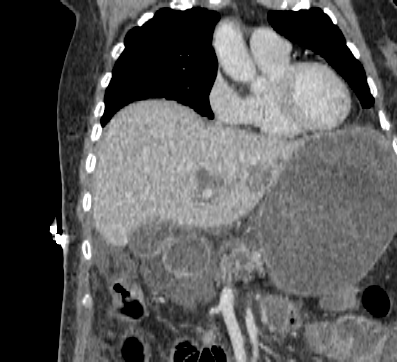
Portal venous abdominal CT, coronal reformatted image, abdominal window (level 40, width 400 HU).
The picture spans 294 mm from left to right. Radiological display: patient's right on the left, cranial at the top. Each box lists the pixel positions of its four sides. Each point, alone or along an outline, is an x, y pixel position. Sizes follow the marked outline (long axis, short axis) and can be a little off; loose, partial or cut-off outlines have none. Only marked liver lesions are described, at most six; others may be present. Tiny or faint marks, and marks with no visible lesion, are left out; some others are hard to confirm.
FINDINGS: Two marked liver lesions are seen on this plane. (1) Hypoattenuating lesion, 25 x 20 mm, in the left lobe, outline (258, 162) (266, 162) (267, 165) (271, 165) (272, 180) (271, 183) (267, 185) (266, 188) (262, 188) (261, 191) (250, 191) (250, 189) (247, 188) (244, 183) (244, 178) (247, 175) (248, 168) (251, 168) (252, 165) (257, 165). (2) Hypoattenuating focal lesion mainly in the left lobe, at (203, 178). Only its margin lies in this plane. Lesion 1 measures about 50 HU against about 95 HU in the liver around it. It is partially enhancing, ranging from about 25 to 80 HU.
Summary: Two liver lesions in the left lobe on this plane.